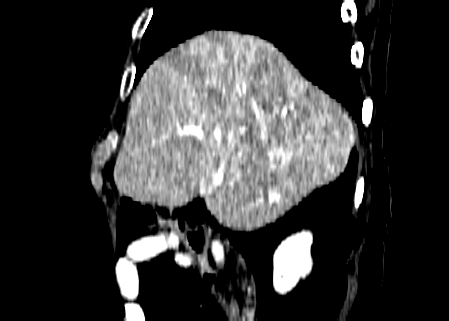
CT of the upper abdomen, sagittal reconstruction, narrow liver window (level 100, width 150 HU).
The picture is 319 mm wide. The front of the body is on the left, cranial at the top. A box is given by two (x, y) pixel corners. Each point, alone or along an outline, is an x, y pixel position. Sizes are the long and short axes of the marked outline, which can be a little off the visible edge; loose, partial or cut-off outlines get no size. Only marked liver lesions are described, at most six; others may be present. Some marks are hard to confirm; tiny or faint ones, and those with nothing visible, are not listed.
- Findings: A mildly hypoattenuating focal lesion is seen in the right lobe.
- Appearance: It measures about 115 HU against about 125 HU in the liver around it.
- Position: It lies at (280, 130).
- Impression: Mildly hypoattenuating focal lesion in the right lobe on this plane.